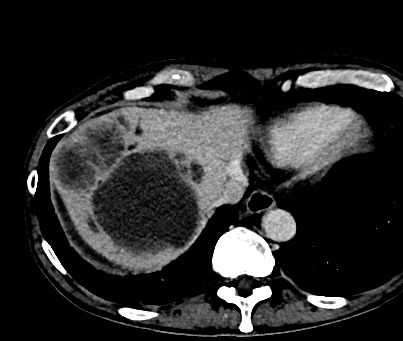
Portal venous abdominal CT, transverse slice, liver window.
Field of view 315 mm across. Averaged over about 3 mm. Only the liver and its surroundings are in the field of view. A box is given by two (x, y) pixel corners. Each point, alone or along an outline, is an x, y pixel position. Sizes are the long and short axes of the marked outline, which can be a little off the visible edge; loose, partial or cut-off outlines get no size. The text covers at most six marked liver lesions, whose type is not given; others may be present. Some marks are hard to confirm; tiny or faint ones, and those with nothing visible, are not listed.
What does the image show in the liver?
Lobulated hypoattenuating lesion mainly in the right lobe, about 126 by 88 mm overall.
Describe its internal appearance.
It is hypoattenuating to the liver parenchyma by about 60 HU (25 versus 85 HU). Its outline is notched, as when neighboring lesions touch.
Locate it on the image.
Its bounding box is (54, 118)-(202, 254).